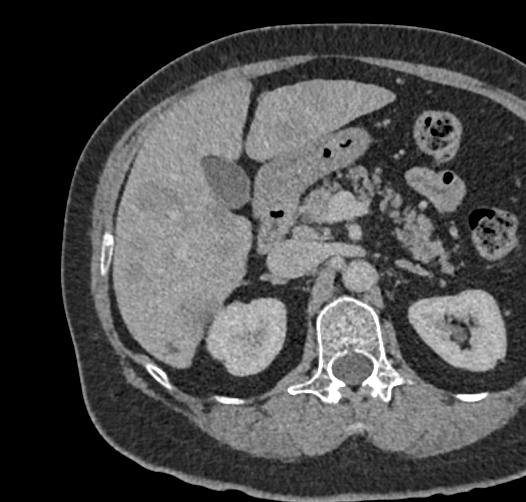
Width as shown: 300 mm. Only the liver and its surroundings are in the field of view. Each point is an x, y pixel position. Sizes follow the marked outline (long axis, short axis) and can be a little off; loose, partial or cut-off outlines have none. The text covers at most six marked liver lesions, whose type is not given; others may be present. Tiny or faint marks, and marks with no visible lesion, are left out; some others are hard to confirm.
Portal venous liver CT, axial image, soft-tissue window, W 400 L 40.
FINDINGS: This slice shows at least six marked areas, which belong to at least five liver lesions. (1a) Hypoattenuating part, in the right hepatic lobe, at (158, 199). (1b) Hypoattenuating part, in the right liver lobe, at (214, 216). (2) Round hypoattenuating lesion, 23 x 22 mm, in the right hepatic lobe, at (197, 314). (3) 13 x 13 mm rounded hypoattenuating lesion in the right lobe, at (135, 272). (4) Hypoattenuating lesion, in the right lobe, at (138, 245). (5) 8 x 6 mm hypoattenuating focal lesion in the right lobe, at (170, 347). Part 1a measures about 60 HU against about 80 HU in the liver around it.
Conclusion: Multiple liver lesions in the right lobe. All are hypoattenuating to the liver.